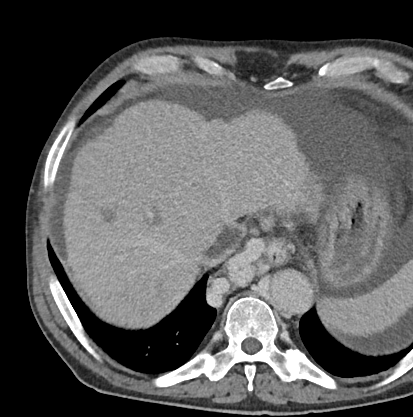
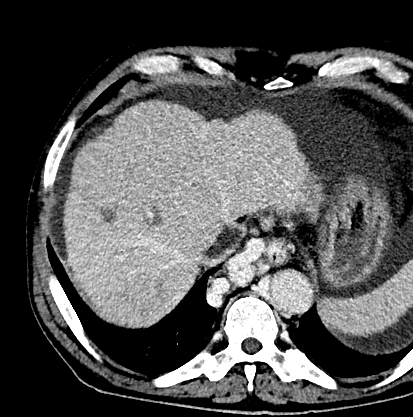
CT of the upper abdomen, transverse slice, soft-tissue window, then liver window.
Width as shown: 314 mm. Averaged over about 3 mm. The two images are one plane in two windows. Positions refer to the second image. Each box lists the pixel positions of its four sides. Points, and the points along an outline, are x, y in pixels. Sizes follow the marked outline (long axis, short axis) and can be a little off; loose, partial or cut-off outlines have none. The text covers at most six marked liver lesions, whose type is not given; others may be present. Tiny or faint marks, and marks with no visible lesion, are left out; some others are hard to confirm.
Findings: Hypoattenuating lesion in the right liver lobe, about 13 x 11 mm. Its attenuation is about 50 HU; the adjacent liver is about 90 HU. It lies within left=100, top=208, right=115, bottom=222.
IMPRESSION: Hypoattenuating lesion, 1.3 cm, in the right liver lobe.